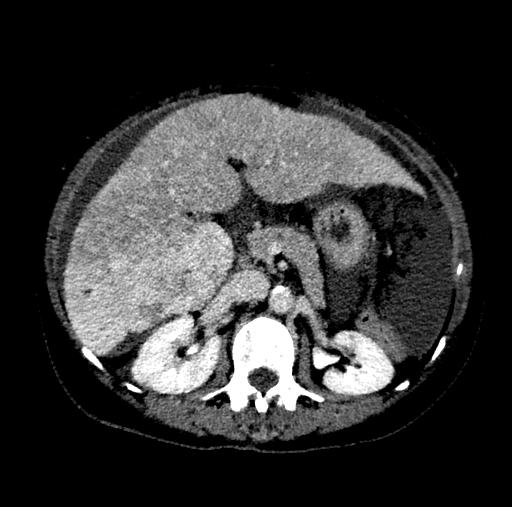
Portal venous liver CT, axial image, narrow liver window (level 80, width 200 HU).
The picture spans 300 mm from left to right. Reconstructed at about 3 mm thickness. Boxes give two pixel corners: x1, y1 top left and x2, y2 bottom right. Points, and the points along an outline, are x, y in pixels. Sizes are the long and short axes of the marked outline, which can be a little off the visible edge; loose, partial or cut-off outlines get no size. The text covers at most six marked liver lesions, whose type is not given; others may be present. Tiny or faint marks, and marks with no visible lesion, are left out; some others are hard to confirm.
FINDINGS: There are four marked areas on this slice; they are parts of three liver lesions. (1a) Hypoattenuating part, in the right lobe, at (151, 312). This slice passes near its lower end. (1b) Hypoattenuating part, in the right lobe, at (178, 286). This slice passes near its lower end. (2) Hypoattenuating focal lesion, in the liver, at (188, 228). It is larger on the slices above. (3) Hypoattenuating lesion, 0.4 cm, in the right hepatic lobe, within x1=84 y1=289 x2=90 y2=294. At this size, lesion 3 is too small to characterize. Part 1a measures about 85 HU against about 115 HU in the liver around it.
Conclusion: Multiple liver lesions. All are hypoattenuating to the liver.